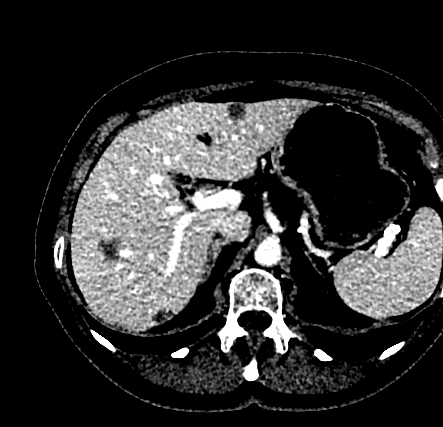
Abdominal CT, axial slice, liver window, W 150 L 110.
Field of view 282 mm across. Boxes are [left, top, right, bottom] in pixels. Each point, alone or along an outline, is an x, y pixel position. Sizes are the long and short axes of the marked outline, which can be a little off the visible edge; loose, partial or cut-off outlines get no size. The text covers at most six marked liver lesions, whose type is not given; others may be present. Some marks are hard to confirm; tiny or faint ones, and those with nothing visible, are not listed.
Findings: Three focal liver lesions are marked on this slice. (1) 16 by 13 mm hypoattenuating focal lesion in the right lobe, outline 111,239 117,239 119,241 119,257 115,261 108,262 104,258 101,243. (2) Hypoattenuating lesion, 11 by 11 mm, in the left lobe, subcapsular, outline 234,103 239,103 244,107 243,116 237,119 232,118 229,114 229,106. (3) 12 by 8 mm oval hypoattenuating lesion in the right hepatic lobe, toward the back, outline 159,311 170,312 172,315 171,318 165,323 156,322 154,320 154,316. Lesion 1 measures about 70 HU against about 140 HU in the liver around it. It is well defined.
IMPRESSION: Three liver lesions in both lobes, the largest 1.6 cm on this slice. All are hypoattenuating to the liver.